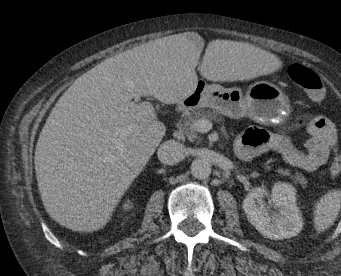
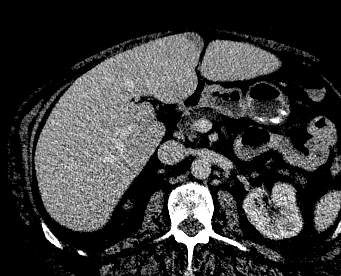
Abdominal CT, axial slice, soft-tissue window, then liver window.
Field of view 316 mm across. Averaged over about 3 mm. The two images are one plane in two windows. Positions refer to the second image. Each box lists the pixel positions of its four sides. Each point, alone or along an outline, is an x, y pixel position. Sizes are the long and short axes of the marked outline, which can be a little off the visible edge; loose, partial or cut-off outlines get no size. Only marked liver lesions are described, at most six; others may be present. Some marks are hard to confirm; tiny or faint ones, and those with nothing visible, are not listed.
Hypoattenuating lesion in the left liver lobe, abutting the liver capsule. It is hypoattenuating to the liver parenchyma by about 25 HU (40 versus 65 HU). Position: (191, 37).